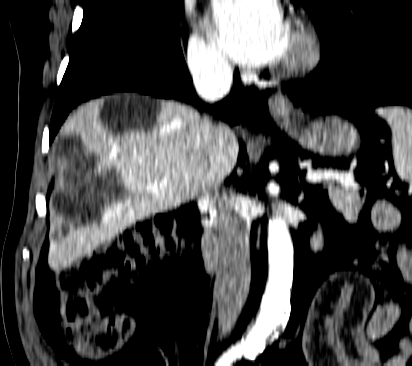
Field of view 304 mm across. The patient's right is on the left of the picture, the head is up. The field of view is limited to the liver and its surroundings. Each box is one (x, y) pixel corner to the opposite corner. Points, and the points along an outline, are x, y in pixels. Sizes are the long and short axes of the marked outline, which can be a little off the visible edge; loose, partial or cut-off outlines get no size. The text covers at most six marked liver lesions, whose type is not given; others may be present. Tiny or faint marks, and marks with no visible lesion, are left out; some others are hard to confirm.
CT of the liver with intravenous contrast, portal venous phase, coronal reconstruction, liver window.
{"findings": "This plane shows two marked liver lesions. (1) Lobulated poorly enhancing, hypoattenuating lesion, 7.9 x 5.4 cm overall, in the right liver lobe, subcapsular, outline 58,135 80,135 86,148 99,156 102,166 117,169 127,199 105,209 97,226 70,229 66,236 55,239 56,220 51,209 51,196 57,185 53,146. (2) 4.6 x 3.1 cm hypoattenuating lesion in the right lobe, outline 122,91 133,91 134,95 150,95 151,98 154,98 155,102 159,102 160,111 157,115 155,128 152,128 151,131 127,131 126,134 110,134 110,132 107,131 100,118 100,108 108,95 121,95.", "appearance": "Lesion 1 measures about 40 HU against about 100 HU in the liver around it. Its outline is notched, as when neighboring lesions touch.", "impression": "Two liver lesions in the right lobe, the largest 7.9 cm on this plane."}